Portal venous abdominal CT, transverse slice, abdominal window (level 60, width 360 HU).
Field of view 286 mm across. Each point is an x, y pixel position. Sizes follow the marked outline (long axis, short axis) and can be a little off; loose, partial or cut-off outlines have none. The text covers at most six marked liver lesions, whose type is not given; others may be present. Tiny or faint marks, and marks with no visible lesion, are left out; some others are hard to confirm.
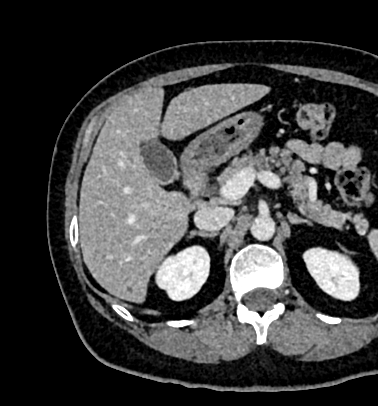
Description: A hypoattenuating lesion is seen in the right hepatic lobe, posteriorly. This slice passes near its upper end. It lies at (129, 289).
Conclusion: Hypoattenuating lesion in the right hepatic lobe.